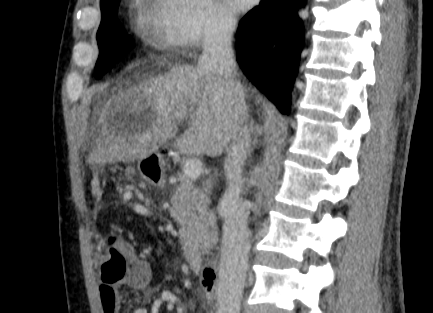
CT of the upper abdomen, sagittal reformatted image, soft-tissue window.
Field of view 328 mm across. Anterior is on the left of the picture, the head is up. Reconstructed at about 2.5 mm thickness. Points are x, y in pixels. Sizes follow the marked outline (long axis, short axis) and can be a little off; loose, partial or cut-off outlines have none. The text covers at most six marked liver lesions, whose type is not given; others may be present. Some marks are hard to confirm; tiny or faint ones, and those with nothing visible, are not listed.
This plane shows a hypoattenuating mass lesion in the left lobe, about 4.2 x 3.8 cm. Its attenuation is about 30 HU; the adjacent liver is about 75 HU.